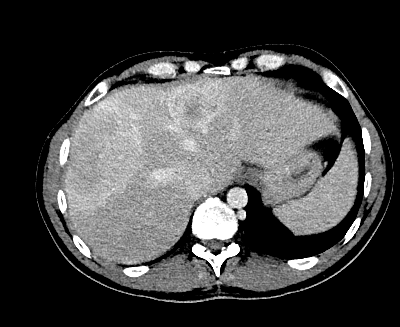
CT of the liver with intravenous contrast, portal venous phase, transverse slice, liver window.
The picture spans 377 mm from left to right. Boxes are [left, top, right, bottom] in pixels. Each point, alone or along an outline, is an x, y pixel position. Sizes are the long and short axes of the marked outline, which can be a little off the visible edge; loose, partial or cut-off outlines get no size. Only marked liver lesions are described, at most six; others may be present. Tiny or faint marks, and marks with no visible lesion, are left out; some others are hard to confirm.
Rounded hypoattenuating lesion in the left hepatic lobe, about 21 x 20 mm. Its attenuation is about 75 HU; the adjacent liver is about 95 HU. Its bounding box is [183, 97, 205, 118].